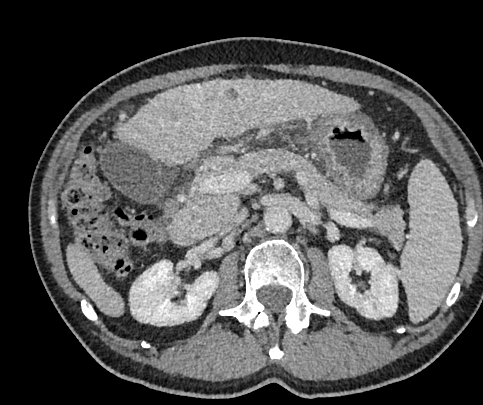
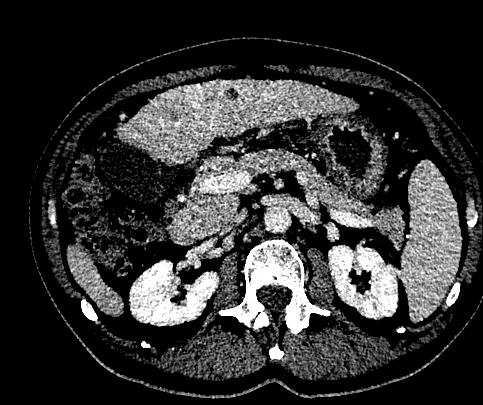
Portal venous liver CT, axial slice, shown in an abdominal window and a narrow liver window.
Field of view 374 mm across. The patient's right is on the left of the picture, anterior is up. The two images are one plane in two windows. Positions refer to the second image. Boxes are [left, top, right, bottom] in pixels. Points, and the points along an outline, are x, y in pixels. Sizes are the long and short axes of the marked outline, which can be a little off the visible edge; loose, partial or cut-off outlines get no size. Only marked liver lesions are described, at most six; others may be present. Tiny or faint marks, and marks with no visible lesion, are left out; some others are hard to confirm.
FINDINGS: This slice shows a hypoattenuating focal lesion in the left liver lobe. It is larger on the slices above. Position: (232, 94).
Conclusion: Hypoattenuating focal lesion in the left liver lobe on this slice.